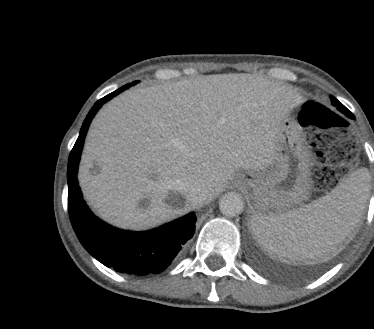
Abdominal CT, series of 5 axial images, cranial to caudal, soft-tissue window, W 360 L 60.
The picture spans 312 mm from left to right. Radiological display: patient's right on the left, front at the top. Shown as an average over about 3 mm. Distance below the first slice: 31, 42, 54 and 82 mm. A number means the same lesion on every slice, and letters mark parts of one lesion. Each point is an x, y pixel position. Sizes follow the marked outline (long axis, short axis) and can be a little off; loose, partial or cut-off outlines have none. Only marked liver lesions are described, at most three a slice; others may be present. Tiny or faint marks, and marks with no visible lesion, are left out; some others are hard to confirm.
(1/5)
Four focal liver lesions are marked on this slice. (1) Hypoattenuating focal lesion, 19 by 15 mm, in the liver, at (175, 200). (2) Hypoattenuating lesion, 12 by 10 mm, in the right liver lobe, at (144, 203). (3) 11 by 11 mm rounded hypoattenuating lesion in the right liver lobe, at (94, 168). Lesion 1 measures about 30 HU against about 95 HU in the liver around it. Its margin is well defined.
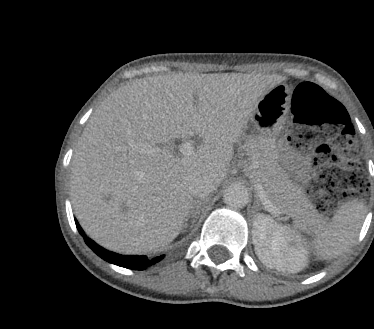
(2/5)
(4) This slice shows a hypoattenuating lesion in the right lobe, toward the back. Location on the image: (124, 208).
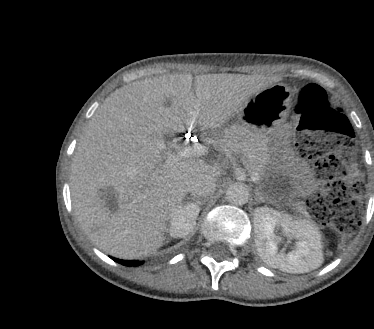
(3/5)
Two marked liver lesions are seen on this slice. (5) Ovoid hypoattenuating lesion, 25 by 17 mm, in the right hepatic lobe, at (108, 196). (6) 10 by 10 mm hypoattenuating lesion in the liver, at (167, 102). Lesion 5 measures about 40 HU against about 90 HU in the liver around it.
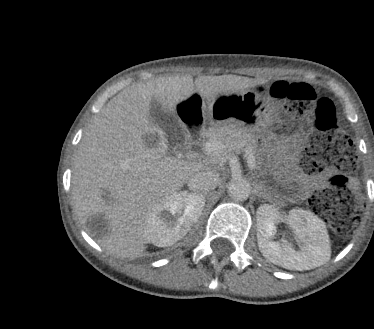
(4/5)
Three focal liver lesions are marked on this slice. (7) Hypoattenuating focal lesion, 25 by 22 mm, in the right hepatic lobe, toward the back, at (97, 226). (8) Rounded hypoattenuating focal lesion, 16 by 15 mm, in the liver, at (152, 140). (5) Hypoattenuating lesion, in the right liver lobe, at (107, 196). It is larger on the slices above. Lesion 7's attenuation is about 35 HU; the adjacent liver is about 90 HU.
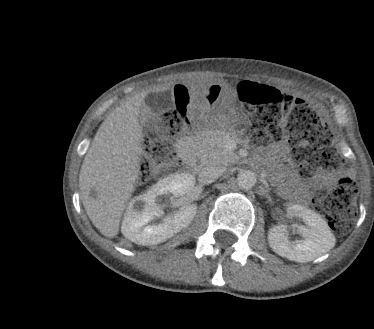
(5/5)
(9) A hypoattenuating focal lesion is seen in the right hepatic lobe; it measures about 8 mm on this slice. Location on the image: (93, 193).
Impression: These slices show ten marked liver lesions. The largest by volume has a longest axial diameter of 25 mm over all slices, spans 26 mm from top to bottom and holds about 6.6 mL.